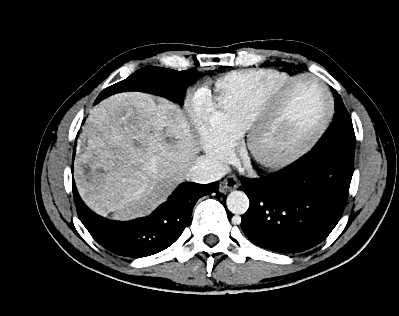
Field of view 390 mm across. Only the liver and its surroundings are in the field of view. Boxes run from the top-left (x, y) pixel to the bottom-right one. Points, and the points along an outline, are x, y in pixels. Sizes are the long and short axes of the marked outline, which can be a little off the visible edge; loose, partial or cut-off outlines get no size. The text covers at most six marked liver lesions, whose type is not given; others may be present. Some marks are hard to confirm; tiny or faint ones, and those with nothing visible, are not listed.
Abdominal CT, portal venous phase, axial slice, liver window.
On this image: This slice shows a large nearly isoattenuating mass mainly in the right lobe. Position: (118, 154).
Impression: Large nearly isoattenuating mass mainly in the right lobe.